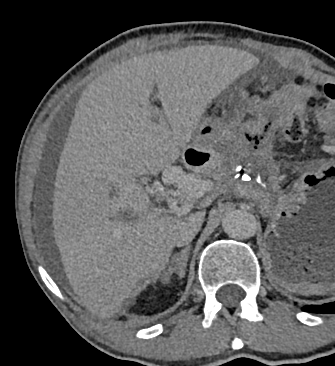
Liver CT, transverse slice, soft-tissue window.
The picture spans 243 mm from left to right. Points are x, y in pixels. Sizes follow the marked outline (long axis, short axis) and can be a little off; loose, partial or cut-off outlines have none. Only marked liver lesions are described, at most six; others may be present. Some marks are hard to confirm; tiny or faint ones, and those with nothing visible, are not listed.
This slice shows at least two marked liver lesions. (1) 1.8 x 1.2 cm oval hypoattenuating focal lesion in the right lobe, at (127, 216). (2) Hypoattenuating focal lesion, 0.9 cm, in the right liver lobe, at (113, 191). At this size, lesion 2 is too small to characterize. Lesion 1's attenuation is about 35 HU; the adjacent liver is about 70 HU.